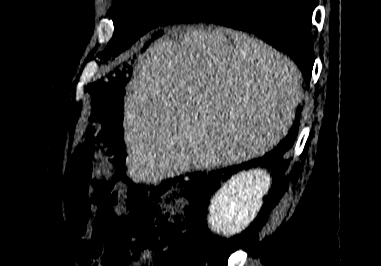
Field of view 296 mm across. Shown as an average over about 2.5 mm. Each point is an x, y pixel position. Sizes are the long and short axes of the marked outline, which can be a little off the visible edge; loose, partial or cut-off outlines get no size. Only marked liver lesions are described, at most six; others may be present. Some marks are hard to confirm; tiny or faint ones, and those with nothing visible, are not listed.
CT abdomen with intravenous contrast, portal venous phase, sagittal reformatted image, narrow liver window (level 80, width 160 HU).
Description: No liver lesion is outlined on this plane.